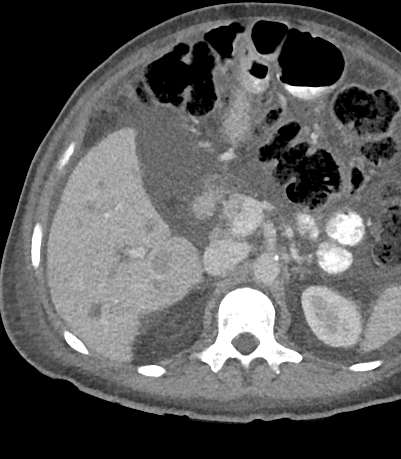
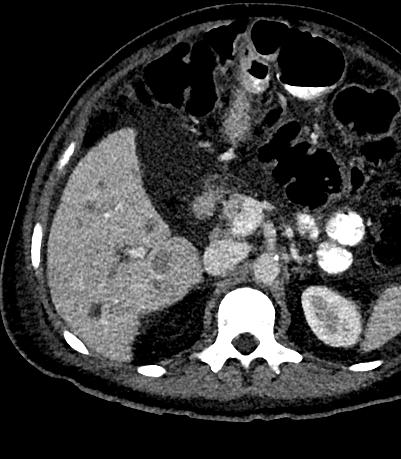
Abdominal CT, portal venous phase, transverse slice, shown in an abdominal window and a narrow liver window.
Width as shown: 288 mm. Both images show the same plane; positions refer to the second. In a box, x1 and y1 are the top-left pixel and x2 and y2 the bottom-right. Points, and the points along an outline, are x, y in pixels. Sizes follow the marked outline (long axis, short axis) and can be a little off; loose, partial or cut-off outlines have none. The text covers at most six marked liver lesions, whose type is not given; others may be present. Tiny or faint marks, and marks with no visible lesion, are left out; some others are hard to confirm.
{"findings": "At least four marked liver lesions are seen on this slice. (1) Hypoattenuating lesion, 1.6 x 1.3 cm, in the right liver lobe, outline 161,252 168,254 170,257 169,269 164,273 158,273 155,271 152,262 154,256. (2) Hypoattenuating focal lesion, 1.2 x 1.0 cm, in the right liver lobe, toward the back, outline 92,304 101,305 101,314 98,318 90,317 88,314. (3) Oval hypoattenuating lesion, 1.0 x 0.8 cm, in the right lobe, outline 150,219 155,220 157,223 151,231 147,231 145,225. (4) 0.6 cm hypoattenuating focal lesion in the right liver lobe, outline 87,203 92,203 93,209 88,209 86,207.", "appearance": "Lesion 1's attenuation is about 75 HU; the adjacent liver is about 105 HU.", "impression": "Multiple liver lesions in the right lobe, up to 1.6 cm here. All are hypoattenuating to the liver."}